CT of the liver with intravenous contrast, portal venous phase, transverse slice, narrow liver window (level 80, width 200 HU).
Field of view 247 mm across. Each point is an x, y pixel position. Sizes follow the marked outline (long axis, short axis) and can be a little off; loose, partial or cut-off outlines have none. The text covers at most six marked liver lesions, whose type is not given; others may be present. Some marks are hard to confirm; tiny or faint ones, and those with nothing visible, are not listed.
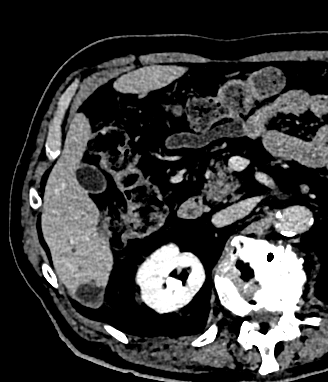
Description: Hypoattenuating lesion in the right liver lobe, toward the back, abutting the liver capsule, about 21 by 17 mm. It measures about 20 HU against about 100 HU in the liver around it.
Impression: Hypoattenuating lesion in the right liver lobe, up to 2.1 cm here.